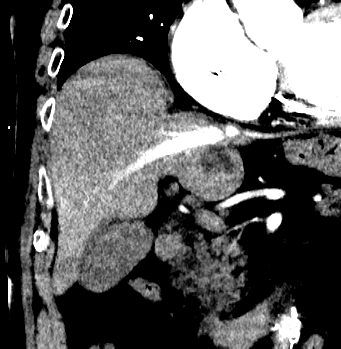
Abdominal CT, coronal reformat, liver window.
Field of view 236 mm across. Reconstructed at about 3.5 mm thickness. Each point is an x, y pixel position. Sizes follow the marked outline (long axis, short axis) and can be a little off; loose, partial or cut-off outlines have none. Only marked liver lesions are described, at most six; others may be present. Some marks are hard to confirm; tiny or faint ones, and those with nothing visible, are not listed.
This plane shows an oval hypoattenuating lesion in the liver, about 25 x 17 mm. Its attenuation is about 10 HU; the adjacent liver is about 50 HU.